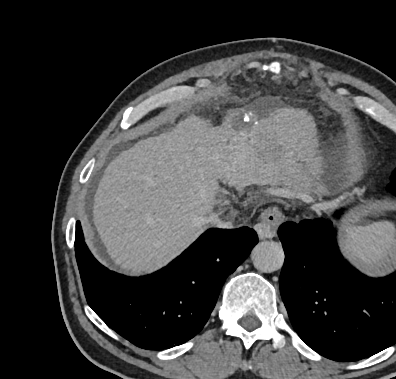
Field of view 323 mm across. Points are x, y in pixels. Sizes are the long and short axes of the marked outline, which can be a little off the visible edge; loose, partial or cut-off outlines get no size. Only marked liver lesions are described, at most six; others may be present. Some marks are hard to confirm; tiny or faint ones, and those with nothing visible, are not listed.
Abdominal CT, axial image, soft-tissue window.
- Findings: Two focal liver lesions are marked on this slice. (1) Hypoattenuating lesion in the liver, at (270, 152). (2) Hypoattenuating focal lesion, 19 x 16 mm, in the liver, at (239, 121).
- Appearance: Lesion 1 is hypoattenuating to the liver parenchyma by about 20 HU (65 versus 85 HU).
- Impression: Two liver lesions on this slice.